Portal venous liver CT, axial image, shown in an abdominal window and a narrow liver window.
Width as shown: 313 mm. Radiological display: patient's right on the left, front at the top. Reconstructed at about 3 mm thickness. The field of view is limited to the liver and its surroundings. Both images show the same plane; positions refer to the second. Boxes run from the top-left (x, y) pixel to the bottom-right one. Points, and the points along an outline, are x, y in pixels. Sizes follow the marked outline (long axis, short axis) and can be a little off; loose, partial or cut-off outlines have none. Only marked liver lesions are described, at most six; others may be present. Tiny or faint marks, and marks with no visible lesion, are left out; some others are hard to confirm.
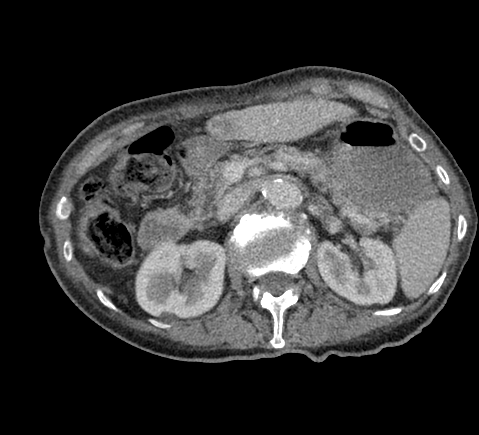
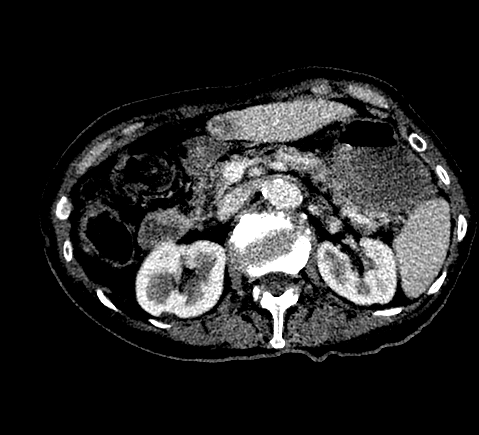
{"findings": "This slice shows a hypoattenuating, poorly enhancing lesion in the liver.", "appearance": "It measures about 60 HU against about 90 HU in the liver around it.", "position": "(226, 126).", "impression": "Hypoattenuating, poorly enhancing lesion in the liver."}